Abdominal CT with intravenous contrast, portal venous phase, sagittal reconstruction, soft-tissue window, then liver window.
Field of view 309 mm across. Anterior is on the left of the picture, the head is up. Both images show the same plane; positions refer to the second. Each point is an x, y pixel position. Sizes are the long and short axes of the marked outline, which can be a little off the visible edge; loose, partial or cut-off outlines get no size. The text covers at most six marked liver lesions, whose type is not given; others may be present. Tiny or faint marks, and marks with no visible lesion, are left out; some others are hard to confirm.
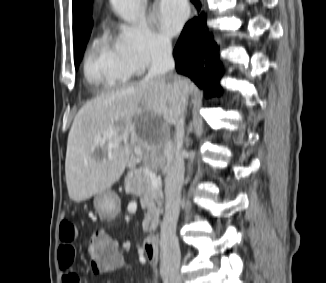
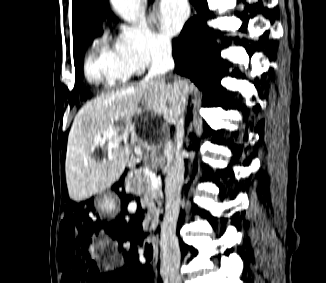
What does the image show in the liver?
There are three marked areas on this plane; they are parts of two liver lesions. (1) Poorly enhancing, hypoattenuating lesion, 36 by 29 mm, in the liver, at (150, 127). (2a) 14 by 12 mm hypoattenuating, poorly enhancing part in the left hepatic lobe, at (99, 153). (2b) Hypoattenuating part, in the liver, at (121, 123).
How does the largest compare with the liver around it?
Lesion 1's attenuation is about 40 HU; the adjacent liver is about 105 HU.